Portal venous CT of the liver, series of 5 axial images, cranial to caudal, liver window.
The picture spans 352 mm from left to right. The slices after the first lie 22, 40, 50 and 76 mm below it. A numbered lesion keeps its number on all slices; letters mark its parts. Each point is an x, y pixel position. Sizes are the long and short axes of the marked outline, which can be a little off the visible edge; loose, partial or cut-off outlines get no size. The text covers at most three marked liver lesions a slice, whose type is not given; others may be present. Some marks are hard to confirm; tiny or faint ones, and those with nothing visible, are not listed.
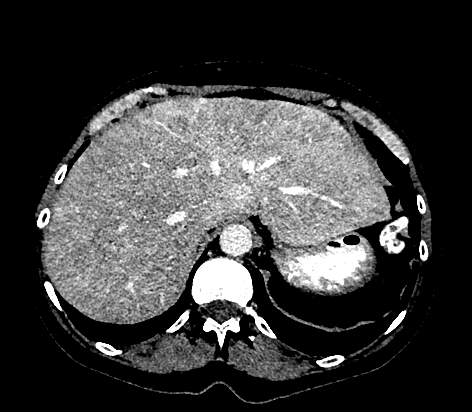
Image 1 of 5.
This slice shows at least two marked liver lesions. (1) Hypoattenuating lesion in the left hepatic lobe, at (179, 124). This slice passes near its upper end. (2) Hypoattenuating lesion in the left liver lobe, at (258, 115). Lesion 1's attenuation is about 90 HU; the adjacent liver is about 110 HU.
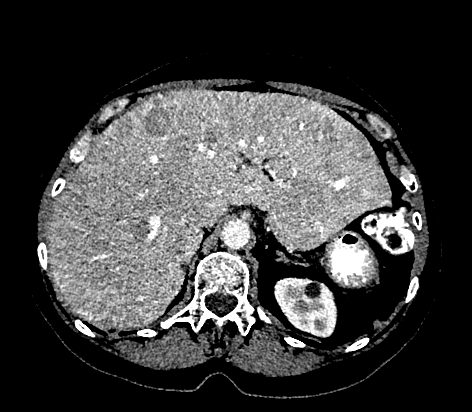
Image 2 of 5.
This slice shows at least four marked liver lesions. (1) 22 by 21 mm rounded hypoattenuating lesion in the liver, at (157, 122). (3) Hypoattenuating focal lesion, 18 by 15 mm, in the right hepatic lobe, at (140, 230). (4) Rounded hypoattenuating lesion, 11 by 9 mm, in the left lobe, at (327, 129). Lesion 1's attenuation is about 80 HU; the adjacent liver is about 100 HU.
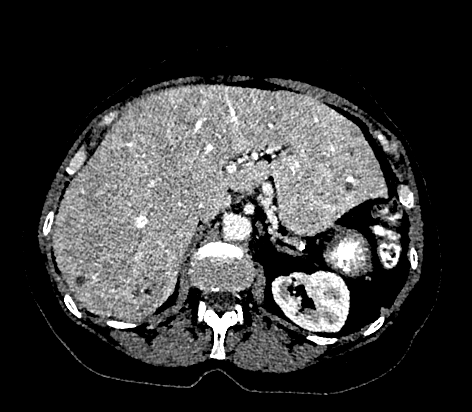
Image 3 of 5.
This slice shows at least three marked liver lesions. (5) Slightly hypoattenuating lesion, in the right liver lobe, posteriorly, at (151, 286). (6) Hypoattenuating focal lesion, 8 mm, in the right liver lobe, toward the back, at (80, 280). (7) 7 mm hypoattenuating lesion in the left liver lobe, at (348, 186). Lesion 6 is too small to characterize. Lesion 5's attenuation is about 85 HU; the adjacent liver is about 100 HU.
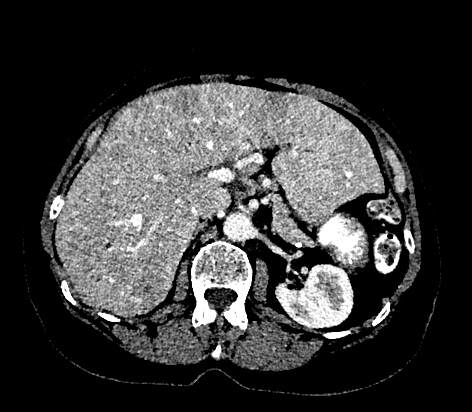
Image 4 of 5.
This slice shows at least three marked liver lesions. (5) Lesion with heterogeneous contrast enhancement, in the right hepatic lobe, posteriorly, at (150, 285). (8) 25 by 23 mm rounded slightly hypoattenuating lesion in the left hepatic lobe, at (186, 102). (9) 3 mm hypoattenuating focal lesion in the right hepatic lobe, at (107, 246). Lesion 9 is too small to characterize.
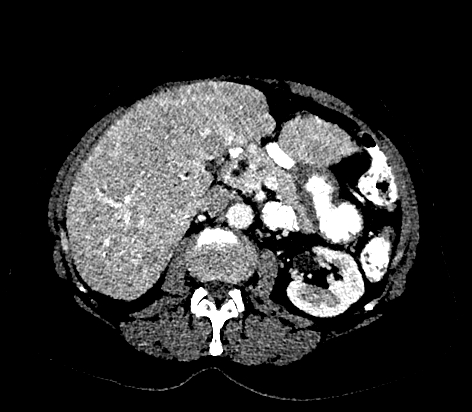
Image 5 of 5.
At least two marked liver lesions are seen on this slice. (10) Round mildly hypoattenuating lesion, 16 by 15 mm, in the left lobe, at (213, 144). (5) Rounded slightly hypoattenuating focal lesion, 12 by 11 mm, in the right liver lobe, at (150, 258). Lesion 10 measures about 90 HU against about 105 HU in the liver around it.
Conclusion: More than 15 liver lesions are marked in the scan in both lobes.